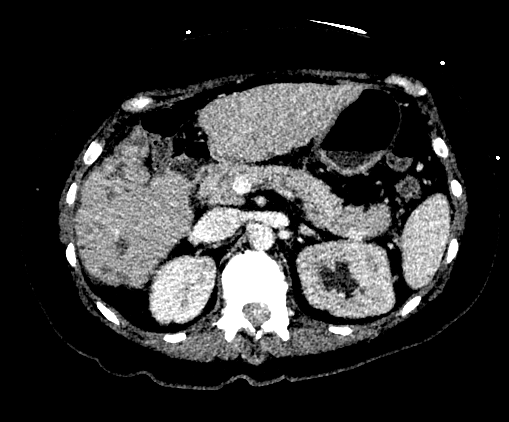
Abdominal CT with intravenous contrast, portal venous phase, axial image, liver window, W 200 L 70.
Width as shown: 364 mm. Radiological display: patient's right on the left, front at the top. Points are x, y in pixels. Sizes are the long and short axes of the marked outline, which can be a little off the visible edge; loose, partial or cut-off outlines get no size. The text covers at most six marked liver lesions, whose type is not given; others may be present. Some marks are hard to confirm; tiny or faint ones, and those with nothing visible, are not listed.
At least four marked liver lesions are seen on this slice. (1) Oval poorly enhancing, hypoattenuating lesion, 1.5 x 1.1 cm, in the right lobe, at (119, 172). (2) Hypoattenuating lesion, 1.2 x 1.0 cm, in the right liver lobe, at (121, 246). (3) 0.8 cm hypoattenuating lesion in the right hepatic lobe, posteriorly, at (104, 271). (4) Hypoattenuating lesion, 0.6 cm, in the right liver lobe, at (110, 194). At this size, lesions 3 and 4 are too small to characterize. Lesion 1's attenuation is about 50 HU; the adjacent liver is about 90 HU.